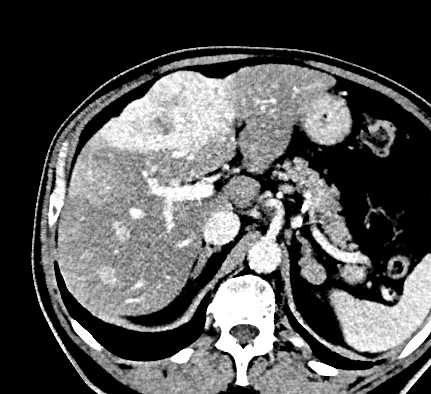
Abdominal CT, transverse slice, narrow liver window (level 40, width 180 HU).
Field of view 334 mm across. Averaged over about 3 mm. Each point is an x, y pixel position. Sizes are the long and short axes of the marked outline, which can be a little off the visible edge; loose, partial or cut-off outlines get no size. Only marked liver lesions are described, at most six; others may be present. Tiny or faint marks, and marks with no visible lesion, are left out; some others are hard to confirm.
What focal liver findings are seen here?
At least three marked liver lesions are seen on this slice. (1) Large mass, mainly in the left lobe, subcapsular, at (180, 100). (2) Hyperattenuating lesion, 12 by 10 mm, in the right hepatic lobe, posteriorly, at (106, 274). (3) Hyperattenuating lesion, in the right liver lobe, at (121, 232).